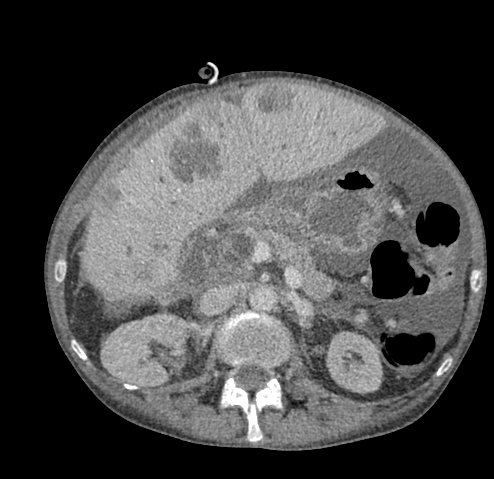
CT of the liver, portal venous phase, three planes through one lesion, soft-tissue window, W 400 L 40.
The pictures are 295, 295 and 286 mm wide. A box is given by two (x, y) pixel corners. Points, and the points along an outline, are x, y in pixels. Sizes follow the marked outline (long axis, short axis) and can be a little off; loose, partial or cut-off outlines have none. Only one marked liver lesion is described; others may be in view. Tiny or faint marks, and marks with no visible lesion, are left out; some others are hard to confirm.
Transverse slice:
This slice shows a poorly enhancing, hypoattenuating focal lesion in the left hepatic lobe. Its attenuation is about 55 HU; the adjacent liver is about 100 HU. It lies at (276, 102).
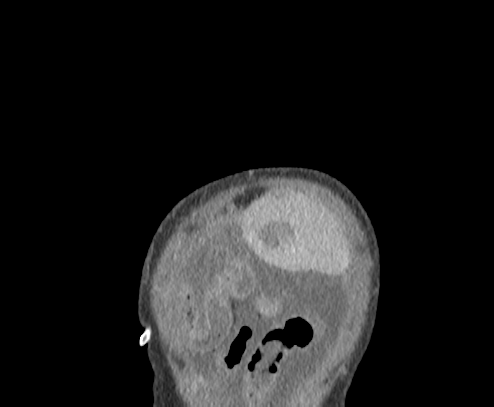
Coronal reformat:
It lies at (274, 236).
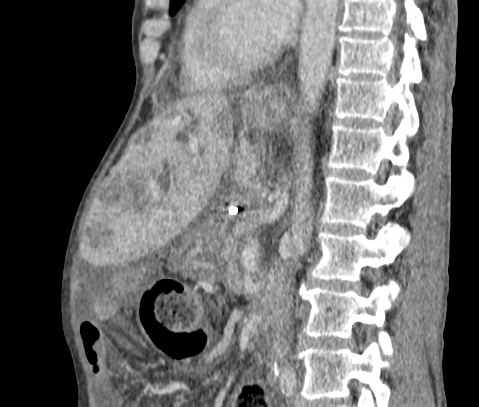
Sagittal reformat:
It lies at (103, 233).
IMPRESSION: Poorly enhancing, hypoattenuating focal lesion in the left hepatic lobe.